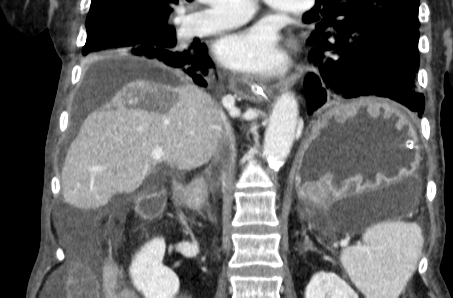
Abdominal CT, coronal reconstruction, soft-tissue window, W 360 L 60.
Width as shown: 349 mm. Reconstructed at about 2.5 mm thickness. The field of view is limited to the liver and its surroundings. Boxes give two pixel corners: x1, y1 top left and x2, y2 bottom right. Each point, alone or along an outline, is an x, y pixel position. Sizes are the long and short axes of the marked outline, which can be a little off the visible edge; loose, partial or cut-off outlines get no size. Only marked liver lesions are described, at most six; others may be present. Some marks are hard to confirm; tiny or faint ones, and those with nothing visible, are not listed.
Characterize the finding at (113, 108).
Hypoattenuating lesion in the right liver lobe.
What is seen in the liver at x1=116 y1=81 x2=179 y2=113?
Hypoattenuating lesion in the right hepatic lobe, about 4.9 x 2.5 cm. It is hypoattenuating to the liver parenchyma by about 55 HU (65 versus 120 HU). It is heterogeneous, ranging from about 45 to 105 HU.